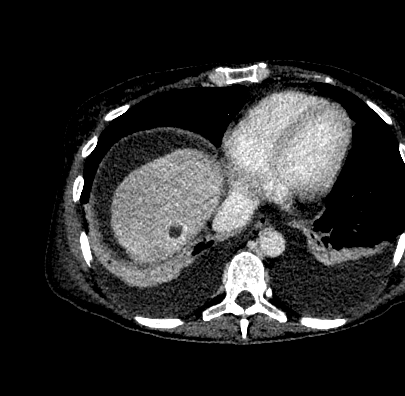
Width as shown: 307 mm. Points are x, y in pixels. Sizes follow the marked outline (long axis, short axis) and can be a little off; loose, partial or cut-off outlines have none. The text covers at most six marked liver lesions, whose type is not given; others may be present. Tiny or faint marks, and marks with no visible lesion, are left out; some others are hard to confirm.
CT of the upper abdomen with intravenous contrast, portal venous phase, transverse slice, liver window.
Findings: A round hypoattenuating focal lesion is seen in the right liver lobe; it measures about 10 x 10 mm on this slice. It measures about 35 HU against about 115 HU in the liver around it. It is well defined. Location on the image: (175, 231).
Summary: Round hypoattenuating focal lesion, 1.0 cm, in the right liver lobe.